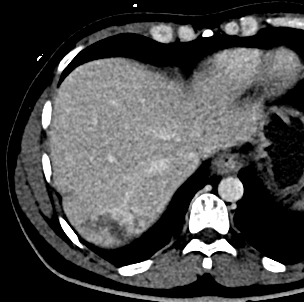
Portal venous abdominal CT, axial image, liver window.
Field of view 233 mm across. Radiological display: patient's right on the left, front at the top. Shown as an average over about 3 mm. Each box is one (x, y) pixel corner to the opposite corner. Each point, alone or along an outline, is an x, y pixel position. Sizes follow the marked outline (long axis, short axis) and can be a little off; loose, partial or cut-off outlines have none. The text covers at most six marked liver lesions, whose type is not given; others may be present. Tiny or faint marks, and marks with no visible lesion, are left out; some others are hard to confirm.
This slice shows a hypoattenuating mass lesion in the right lobe, toward the back. This slice passes near its upper end. It is hypoattenuating to the liver parenchyma by about 40 HU (75 versus 115 HU). It lies at (117, 230).